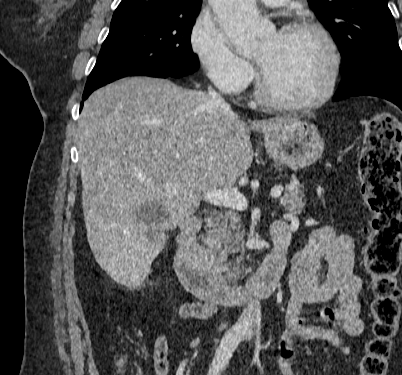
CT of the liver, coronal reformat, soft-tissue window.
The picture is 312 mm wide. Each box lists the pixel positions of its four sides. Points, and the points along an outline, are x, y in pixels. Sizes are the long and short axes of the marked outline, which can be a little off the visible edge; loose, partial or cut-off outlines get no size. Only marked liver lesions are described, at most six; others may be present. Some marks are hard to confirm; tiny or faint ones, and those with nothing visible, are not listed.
Findings: There is a lobulated hypoattenuating lesion in the right hepatic lobe, measuring about 31 by 21 mm overall. It measures about 25 HU against about 80 HU in the liver around it. It may consist of adjoining lesions. It is well defined. It lies within left=138, top=201, right=169, bottom=240.
Impression: Lobulated hypoattenuating lesion, 3.1 cm, in the right hepatic lobe.